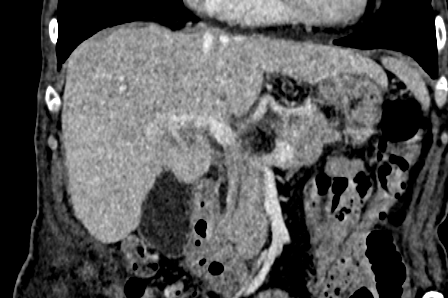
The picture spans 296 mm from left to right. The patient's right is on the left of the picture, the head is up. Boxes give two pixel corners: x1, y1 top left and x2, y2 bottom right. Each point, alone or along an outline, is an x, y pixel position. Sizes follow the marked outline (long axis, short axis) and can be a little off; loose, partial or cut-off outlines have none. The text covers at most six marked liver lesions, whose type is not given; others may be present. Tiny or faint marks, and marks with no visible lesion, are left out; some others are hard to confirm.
Portal venous abdominal CT, coronal reformat, liver window, W 200 L 80.
- Findings: Hypoattenuating lesion in the liver, about 1.1 x 1.0 cm.
- Appearance: It measures about 75 HU against about 100 HU in the liver around it.
- Position: Its bounding box is x1=181 y1=129 x2=195 y2=144.
- Impression: Hypoattenuating lesion in the liver, 1.1 cm on this plane.